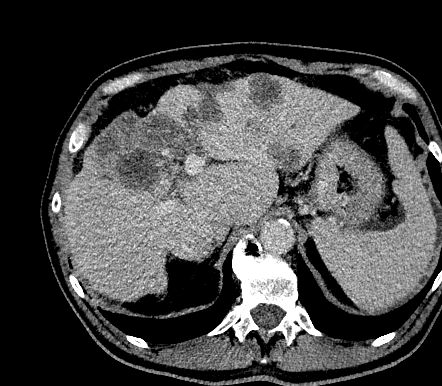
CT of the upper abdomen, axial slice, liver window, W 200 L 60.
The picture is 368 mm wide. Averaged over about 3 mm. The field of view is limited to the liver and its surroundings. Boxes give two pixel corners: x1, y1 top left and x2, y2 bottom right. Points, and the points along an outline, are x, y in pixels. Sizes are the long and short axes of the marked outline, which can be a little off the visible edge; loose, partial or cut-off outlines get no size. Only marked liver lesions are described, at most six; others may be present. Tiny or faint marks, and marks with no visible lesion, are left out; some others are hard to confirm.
- Findings: One marked liver lesion appears as three separate parts on this slice. (1a) Hypoattenuating part mainly in the right lobe, 135 x 62 mm overall, outline 226,81 232,88 215,95 220,119 202,126 191,149 169,148 162,152 172,169 162,174 151,190 134,190 116,180 99,177 96,147 118,118 131,114 139,120 153,115 163,115 174,122 182,120 203,86. (1b) Hypoattenuating part, 32 x 28 mm, in the left hepatic lobe, subcapsular, outline 259,74 264,74 275,78 281,84 281,100 278,103 272,105 266,111 259,111 252,104 249,98 248,86 249,80 253,76. (1c) 30 x 20 mm ovoid hypoattenuating part in the left liver lobe, outline 276,142 284,146 292,146 300,151 302,155 302,160 296,167 287,170 283,168 272,157 268,151 269,146.
- Appearance: Part 1a is hypoattenuating to the liver parenchyma by about 40 HU (40 versus 80 HU). It may consist of adjoining lesions.